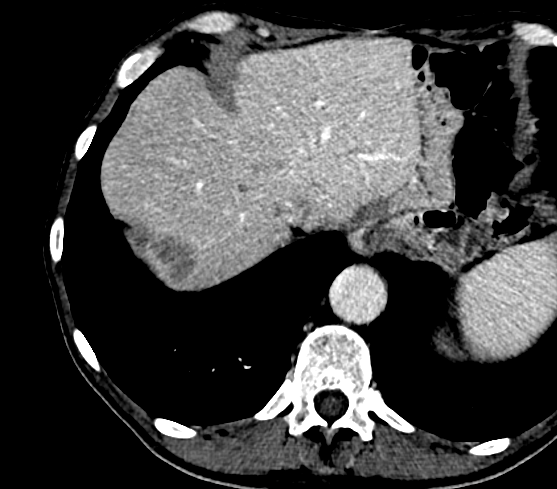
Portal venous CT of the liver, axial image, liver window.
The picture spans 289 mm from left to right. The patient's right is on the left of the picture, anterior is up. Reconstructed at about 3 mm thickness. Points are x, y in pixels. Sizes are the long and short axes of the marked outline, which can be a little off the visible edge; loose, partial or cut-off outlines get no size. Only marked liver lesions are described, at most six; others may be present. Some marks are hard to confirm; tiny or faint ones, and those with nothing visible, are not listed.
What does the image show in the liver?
A hypoattenuating lesion is seen in the right hepatic lobe, abutting the liver capsule; it measures about 26 x 23 mm on this slice.
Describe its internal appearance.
It is hypoattenuating to the liver parenchyma by about 25 HU (70 versus 95 HU).